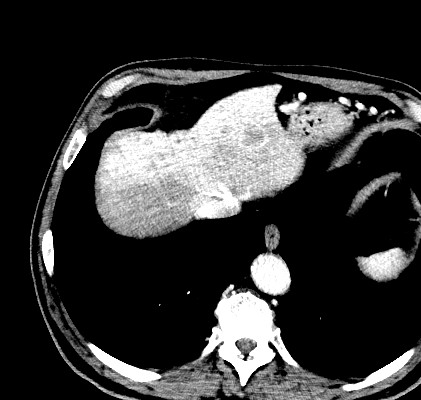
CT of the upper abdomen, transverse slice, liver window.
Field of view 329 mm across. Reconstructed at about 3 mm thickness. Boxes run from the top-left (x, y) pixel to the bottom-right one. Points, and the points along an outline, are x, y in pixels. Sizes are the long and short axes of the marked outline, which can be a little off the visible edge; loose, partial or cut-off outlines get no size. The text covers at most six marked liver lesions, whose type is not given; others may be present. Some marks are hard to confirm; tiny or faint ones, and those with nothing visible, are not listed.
- Findings: Lesion in the left hepatic lobe, about 1.6 x 1.5 cm.
- Position: Its edge follows 249,127 255,127 263,133 263,139 261,142 254,145 249,145 245,143 244,134.
- Impression: Lesion in the left hepatic lobe, up to 1.6 cm here.